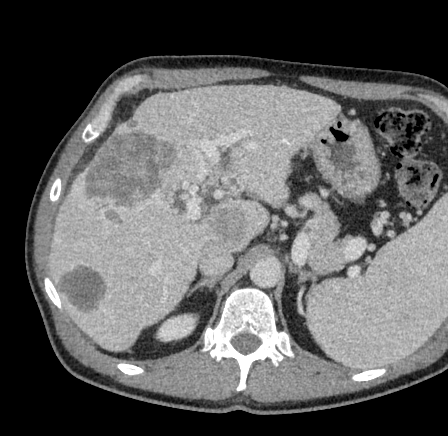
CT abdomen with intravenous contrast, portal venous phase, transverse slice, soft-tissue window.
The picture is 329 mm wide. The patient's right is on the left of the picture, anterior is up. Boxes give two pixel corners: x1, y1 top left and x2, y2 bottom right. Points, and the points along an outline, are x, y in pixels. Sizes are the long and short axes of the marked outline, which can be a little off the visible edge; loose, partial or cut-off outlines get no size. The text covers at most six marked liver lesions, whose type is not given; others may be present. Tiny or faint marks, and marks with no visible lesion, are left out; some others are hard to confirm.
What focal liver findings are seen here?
This slice shows four marked areas, which belong to two liver lesions. (1a) 73 by 51 mm oval hypoattenuating, poorly enhancing part mainly in the right lobe, within x1=86 y1=130 x2=175 y2=205. (2) Round hypoattenuating, poorly enhancing mass lesion, 34 by 32 mm, in the right hepatic lobe, toward the back, within x1=60 y1=267 x2=105 y2=311. (1b) 31 by 26 mm hypoattenuating part in the liver, within x1=208 y1=208 x2=246 y2=245. (1c) Hypoattenuating part, in the right lobe, at (112, 215).
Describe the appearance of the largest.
Part 1a is hypoattenuating to the liver parenchyma by about 60 HU (55 versus 115 HU). It is well defined.